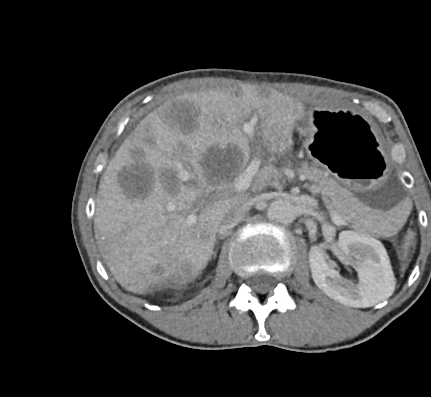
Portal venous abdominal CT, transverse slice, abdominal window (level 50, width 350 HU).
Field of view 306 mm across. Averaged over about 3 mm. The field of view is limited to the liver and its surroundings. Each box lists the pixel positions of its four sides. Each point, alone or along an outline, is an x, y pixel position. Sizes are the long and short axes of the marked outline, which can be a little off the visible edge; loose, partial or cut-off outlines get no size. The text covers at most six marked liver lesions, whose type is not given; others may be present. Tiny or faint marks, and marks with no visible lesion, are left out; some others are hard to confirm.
There are ten marked areas on this slice; they are parts of five liver lesions. (1a) Poorly enhancing, hypoattenuating part mainly in the right lobe, 4.7 x 3.8 cm overall, outline (134, 147) (141, 147) (143, 149) (145, 159) (156, 170) (167, 167) (176, 169) (181, 181) (180, 189) (176, 194) (167, 195) (164, 193) (161, 187) (157, 185) (144, 199) (130, 199) (124, 195) (117, 182) (117, 172) (129, 161) (129, 150). (1b) Rounded poorly enhancing, hypoattenuating part, 3.4 x 3.1 cm, in the liver, outline (214, 144) (221, 146) (233, 144) (236, 145) (243, 153) (243, 169) (230, 183) (213, 185) (208, 183) (202, 175) (199, 165) (200, 155) (207, 147). (1c) 3.0 x 2.5 cm hypoattenuating, poorly enhancing part in the liver, outline (179, 100) (190, 101) (201, 111) (202, 118) (198, 128) (189, 134) (183, 134) (170, 127) (162, 120) (160, 115) (161, 111) (166, 106). (2) 1.1 x 0.9 cm hypoattenuating lesion in the right liver lobe, toward the back, outline (158, 264) (165, 268) (165, 273) (161, 276) (154, 275) (151, 272) (151, 268). (1d) 1.1 x 0.9 cm hypoattenuating, poorly enhancing part in the right liver lobe, toward the front, outline (146, 131) (148, 131) (153, 136) (154, 143) (151, 145) (145, 145) (143, 143) (143, 137). (3) Round hypoattenuating focal lesion in the right liver lobe, posteriorly, at (185, 269). It is larger on the slices above. Part 1a measures about 45 HU against about 90 HU in the liver around it. Its outline is notched, as when neighboring lesions touch.